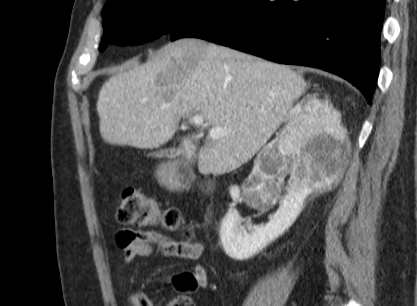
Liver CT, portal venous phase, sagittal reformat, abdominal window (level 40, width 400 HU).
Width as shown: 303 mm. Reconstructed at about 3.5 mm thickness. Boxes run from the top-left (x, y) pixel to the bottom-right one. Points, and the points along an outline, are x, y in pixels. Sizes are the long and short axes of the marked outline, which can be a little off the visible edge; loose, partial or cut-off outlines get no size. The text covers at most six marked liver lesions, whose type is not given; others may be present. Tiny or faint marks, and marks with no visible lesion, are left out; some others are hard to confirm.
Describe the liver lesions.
Hypoattenuating mass in the liver, subcapsular, about 51 x 20 mm.
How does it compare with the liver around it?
Its attenuation is about 75 HU; the adjacent liver is about 100 HU.
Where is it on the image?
Outline: 185,41 200,41 204,45 204,51 194,71 179,85 172,100 165,101 159,94 159,88 156,86 156,74 166,68 171,56 175,56 179,53 179,45 181,43 184,43.